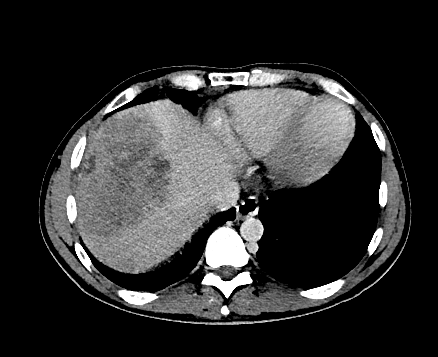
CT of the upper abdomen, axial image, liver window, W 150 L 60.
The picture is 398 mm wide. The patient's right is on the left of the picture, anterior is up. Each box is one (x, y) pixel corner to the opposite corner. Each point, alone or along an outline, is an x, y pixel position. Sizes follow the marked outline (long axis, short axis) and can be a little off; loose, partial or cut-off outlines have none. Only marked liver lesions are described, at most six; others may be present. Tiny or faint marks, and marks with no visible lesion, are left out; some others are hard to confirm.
One marked liver lesion appears as two separate parts on this slice. (1a) Large mildly hypoattenuating part, mainly in the right lobe, at (135, 180). (1b) 13 x 8 mm hypoattenuating part in the right hepatic lobe, outline 90,158 93,158 95,160 95,164 92,170 87,171 86,168 87,162. Part 1a is hypoattenuating to the liver parenchyma by about 15 HU (55 versus 70 HU).